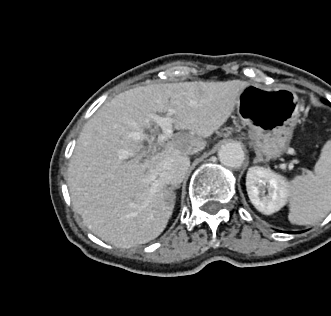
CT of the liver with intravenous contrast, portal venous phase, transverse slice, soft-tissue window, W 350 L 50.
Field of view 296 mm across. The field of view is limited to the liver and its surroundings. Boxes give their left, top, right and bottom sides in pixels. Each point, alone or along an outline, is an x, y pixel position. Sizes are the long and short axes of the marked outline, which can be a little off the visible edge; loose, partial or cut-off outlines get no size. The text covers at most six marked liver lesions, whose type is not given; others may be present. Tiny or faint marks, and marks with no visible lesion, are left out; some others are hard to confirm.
Round hypoattenuating lesion in the liver, about 1.8 x 1.6 cm. Its attenuation is about 75 HU; the adjacent liver is about 100 HU. Its bounding box is left=173, top=134, right=190, bottom=152.